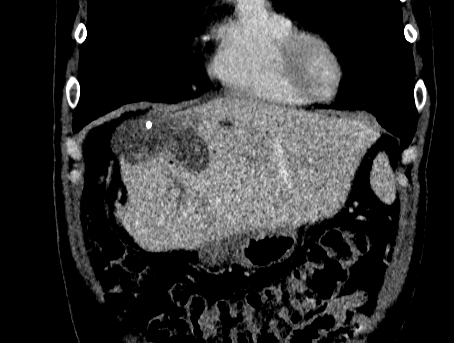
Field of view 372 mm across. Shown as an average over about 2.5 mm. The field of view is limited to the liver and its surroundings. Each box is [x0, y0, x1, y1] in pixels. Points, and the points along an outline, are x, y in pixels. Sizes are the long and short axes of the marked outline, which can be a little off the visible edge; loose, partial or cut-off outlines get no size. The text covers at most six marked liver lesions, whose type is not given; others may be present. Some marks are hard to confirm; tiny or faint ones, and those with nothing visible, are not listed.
CT of the upper abdomen with intravenous contrast, portal venous phase, coronal reconstruction, liver window, W 200 L 90.
This plane shows at least two marked liver lesions. (1) Lobulated hypoattenuating lesion, 7.8 x 4.5 cm overall, in the liver, outline 160,110 167,110 174,116 183,111 194,113 198,121 195,134 203,144 206,155 203,166 187,168 180,164 171,151 166,149 134,164 124,161 117,153 113,147 113,138 122,124 128,121 146,121 153,113. (2) Oval hypoattenuating lesion, 1.0 x 0.8 cm, in the left lobe, outline 224,119 227,119 231,123 231,127 225,128 221,126 220,122 223,121. Lesion 1's attenuation is about 50 HU; the adjacent liver is about 100 HU. Its outline is notched, as when neighboring lesions touch. A markedly hyperattenuating focus of over 500 HU lies within it at (147, 122).